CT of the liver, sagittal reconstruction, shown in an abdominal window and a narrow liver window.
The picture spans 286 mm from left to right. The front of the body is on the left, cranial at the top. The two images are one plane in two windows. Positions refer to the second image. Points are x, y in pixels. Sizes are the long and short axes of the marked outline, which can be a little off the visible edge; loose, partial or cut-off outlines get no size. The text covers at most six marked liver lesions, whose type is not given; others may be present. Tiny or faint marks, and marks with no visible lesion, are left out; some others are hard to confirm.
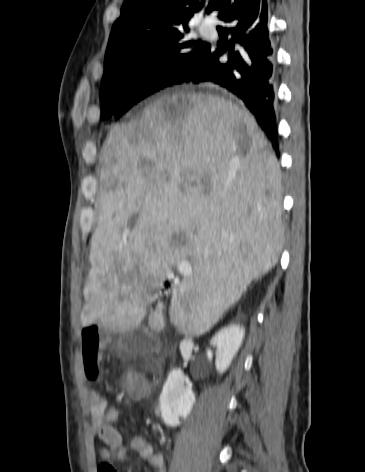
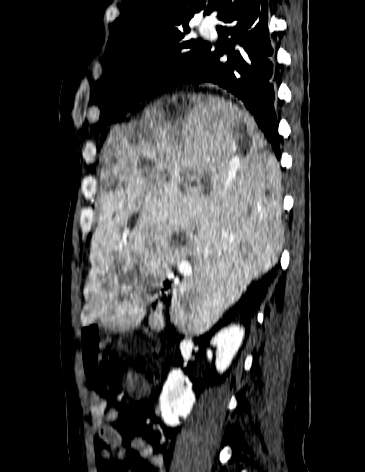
Findings: This plane shows at least seven marked areas, which belong to at least four liver lesions. (1a) Large hypoattenuating part in the liver, at (133, 145). (1b) Large lobulated slightly hypoattenuating part in the liver, at (131, 280). (2) 29 x 27 mm round hypoattenuating focal lesion in the right liver lobe, at (198, 179). (3) Hypoattenuating focal lesion, 27 x 15 mm, in the liver, at (240, 132). (1c) 19 x 16 mm round hypoattenuating part in the right hepatic lobe, at (188, 301). (1d) 17 x 15 mm rounded hypoattenuating part in the right liver lobe, at (178, 240). Part 1a's attenuation is about 80 HU; the adjacent liver is about 100 HU. Its attenuation is heterogeneous, from about 45 to 105 HU. It may consist of adjoining lesions.
IMPRESSION: Multiple liver lesions. All are hypoattenuating to the liver.